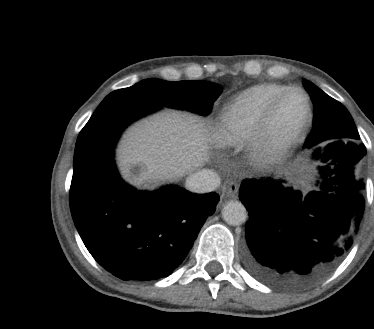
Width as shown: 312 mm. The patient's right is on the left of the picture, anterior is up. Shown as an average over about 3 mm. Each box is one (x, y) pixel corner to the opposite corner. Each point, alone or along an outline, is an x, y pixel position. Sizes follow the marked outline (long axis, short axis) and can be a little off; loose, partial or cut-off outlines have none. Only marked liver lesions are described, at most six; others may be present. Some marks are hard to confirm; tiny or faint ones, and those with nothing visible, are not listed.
CT abdomen, axial image, soft-tissue window, W 360 L 60.
There is an ovoid hypoattenuating focal lesion in the right liver lobe, measuring about 1.5 x 1.2 cm. It is hypoattenuating to the liver parenchyma by about 60 HU (30 versus 90 HU). Its edge follows 137,163 143,164 145,167 144,170 138,176 130,176 129,167 132,164.